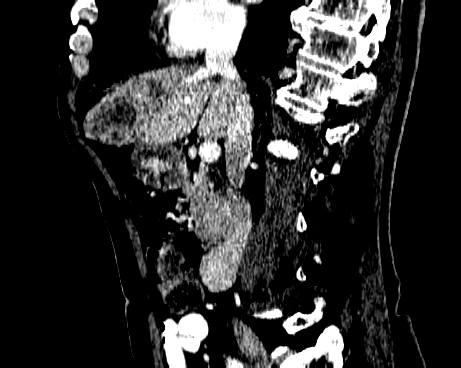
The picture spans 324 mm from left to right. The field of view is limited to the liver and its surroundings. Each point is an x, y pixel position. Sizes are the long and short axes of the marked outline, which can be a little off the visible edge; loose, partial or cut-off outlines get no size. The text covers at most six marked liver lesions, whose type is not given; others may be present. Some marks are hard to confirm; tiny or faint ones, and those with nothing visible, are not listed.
CT abdomen, portal venous phase, sagittal reformat, liver window, W 150 L 100.
- Findings: This plane shows a large hypoattenuating mass lesion in the left hepatic lobe.
- Appearance: Its attenuation is about 70 HU; the adjacent liver is about 110 HU. It is partially enhancing, ranging from about 30 to 110 HU. It could be a cluster of lesions or two adjacent lesions that have merged.
- Position: (114, 120).
- Impression: Large hypoattenuating mass lesion in the left hepatic lobe.